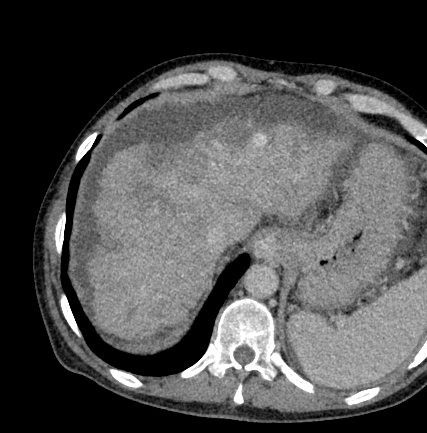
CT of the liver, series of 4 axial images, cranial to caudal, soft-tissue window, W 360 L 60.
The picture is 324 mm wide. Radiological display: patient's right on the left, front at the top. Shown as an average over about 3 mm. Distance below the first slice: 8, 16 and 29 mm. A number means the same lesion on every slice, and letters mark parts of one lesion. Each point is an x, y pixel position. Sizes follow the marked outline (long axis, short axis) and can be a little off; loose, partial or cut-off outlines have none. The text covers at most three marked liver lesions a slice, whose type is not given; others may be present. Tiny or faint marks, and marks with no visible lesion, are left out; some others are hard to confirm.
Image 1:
One marked liver lesion appears as two separate parts on this slice. (1a) 26 x 22 mm hypoattenuating part in the left lobe, at (233, 131). (1b) Rounded hyperattenuating part, 10 x 9 mm, in the left lobe, at (260, 139). Part 1a measures about 50 HU against about 85 HU in the liver around it.
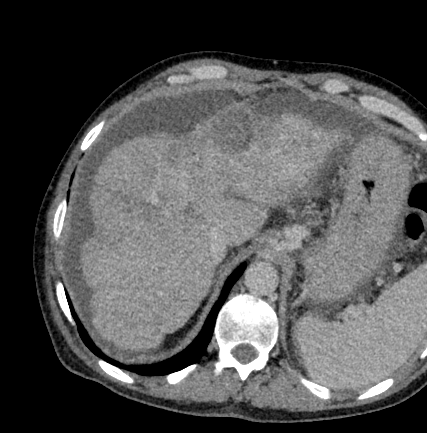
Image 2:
(1) This slice shows a rounded hypoattenuating mass in the left hepatic lobe, about 36 x 34 mm. It is hypoattenuating to the liver parenchyma by about 30 HU (45 versus 75 HU).
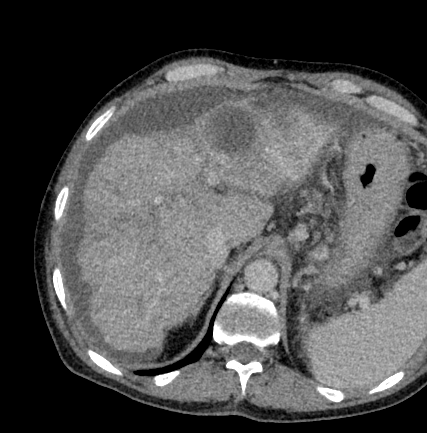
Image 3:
Two focal liver lesions are marked on this slice. (1) 41 x 38 mm hypoattenuating mass in the left hepatic lobe, at (230, 129). (2) Hypoattenuating focal lesion in the left hepatic lobe, at (283, 120). This slice passes near its upper end. Lesion 1 is hypoattenuating to the liver parenchyma by about 45 HU (25 versus 70 HU).
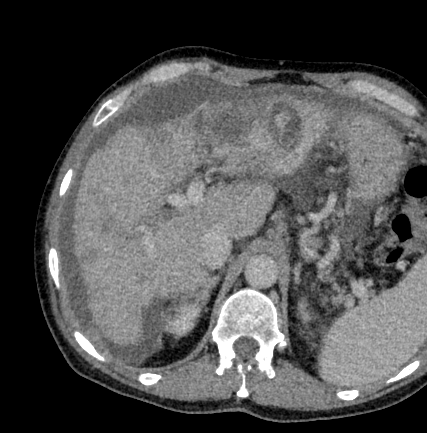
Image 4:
Two marked liver lesions are seen on this slice. (1) Hypoattenuating mass lesion, 36 x 27 mm, in the left lobe, at (230, 126). (2) 36 x 27 mm ovoid hypoattenuating lesion in the left hepatic lobe, at (284, 125). Lesion 1 is hypoattenuating to the liver parenchyma by about 35 HU (35 versus 70 HU).
Summary: These slices show two marked liver lesions in the left lobe. The largest has a longest axial diameter of 42 mm over all slices, spans 46 mm from top to bottom and holds about 32 mL.